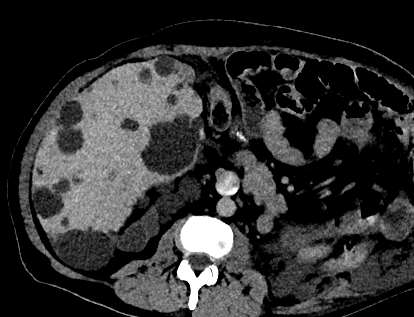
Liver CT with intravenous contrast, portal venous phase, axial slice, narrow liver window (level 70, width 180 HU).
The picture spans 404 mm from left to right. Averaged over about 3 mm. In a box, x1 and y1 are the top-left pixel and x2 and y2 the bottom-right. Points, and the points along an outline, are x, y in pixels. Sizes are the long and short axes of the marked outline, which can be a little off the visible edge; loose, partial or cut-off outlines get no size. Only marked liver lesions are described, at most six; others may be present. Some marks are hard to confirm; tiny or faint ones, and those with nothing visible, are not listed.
There are at least 13 marked areas on this slice; they are parts of at least five liver lesions. (1a) Large ovoid hypoattenuating part in the liver, at (171, 148). This slice passes near its lower end. (1b) Large ovoid hypoattenuating part in the right lobe, at (82, 250). This slice passes near its lower end. (1c) Hypoattenuating part, in the right liver lobe, at (70, 139). This slice passes near its lower end. (2a) Lobulated hypoattenuating part in the right lobe, subcapsular, 44 by 31 mm overall, outline 61,179 66,179 69,182 68,189 66,191 62,192 59,195 60,201 62,203 62,209 59,212 53,212 49,216 44,217 39,214 36,210 34,201 34,193 38,189 48,189 51,192 53,192 55,185. (1d) Hypoattenuating part, in the left hepatic lobe, at (164, 66). This slice passes near its lower end. (1e) Oval hypoattenuating part in the liver, at (129, 125). This slice passes near its lower end. Part 1a is hypoattenuating to the liver parenchyma by about 70 HU (5 versus 75 HU).